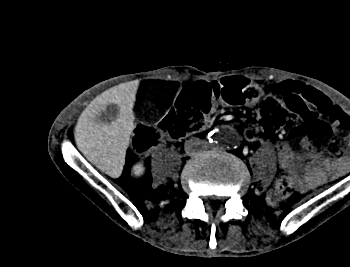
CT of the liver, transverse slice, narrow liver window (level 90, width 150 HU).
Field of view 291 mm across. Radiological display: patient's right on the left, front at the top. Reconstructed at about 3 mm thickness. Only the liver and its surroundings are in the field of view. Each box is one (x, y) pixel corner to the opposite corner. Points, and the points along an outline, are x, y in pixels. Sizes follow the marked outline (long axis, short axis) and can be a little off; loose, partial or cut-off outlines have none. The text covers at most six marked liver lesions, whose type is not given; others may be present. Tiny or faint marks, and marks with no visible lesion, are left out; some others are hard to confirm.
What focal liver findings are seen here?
This slice shows a hypoattenuating lesion in the right liver lobe, about 20 by 13 mm.
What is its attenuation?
It is hypoattenuating to the liver parenchyma by about 40 HU (65 versus 105 HU).
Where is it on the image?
Position: (97, 104) to (118, 122).